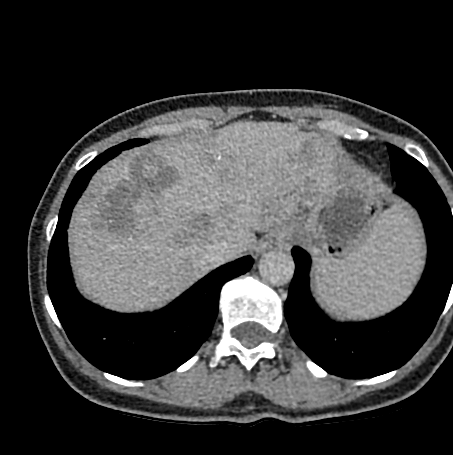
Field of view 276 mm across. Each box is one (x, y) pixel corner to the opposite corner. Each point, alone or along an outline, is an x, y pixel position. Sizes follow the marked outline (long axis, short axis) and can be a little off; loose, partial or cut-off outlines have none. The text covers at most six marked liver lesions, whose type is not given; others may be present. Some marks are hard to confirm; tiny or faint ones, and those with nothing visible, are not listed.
CT abdomen, portal venous phase, transverse slice, soft-tissue window, W 400 L 50.
{"findings": "This slice shows at least two marked areas that join into one lesion outside it. (1a) Large lobulated hypoattenuating part mainly in the right lobe, at (132, 206). (1b) Hypoattenuating part in the liver, at (189, 227).", "appearance": "Part 1a measures about 50 HU against about 90 HU in the liver around it. It enhances only in part, measuring from about 20 to 95 HU. It could be a cluster of lesions or two adjacent lesions that have merged."}